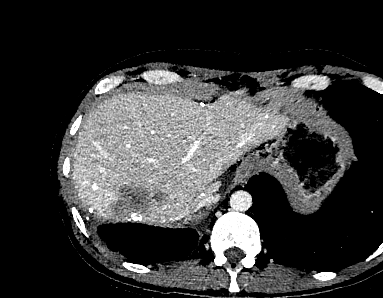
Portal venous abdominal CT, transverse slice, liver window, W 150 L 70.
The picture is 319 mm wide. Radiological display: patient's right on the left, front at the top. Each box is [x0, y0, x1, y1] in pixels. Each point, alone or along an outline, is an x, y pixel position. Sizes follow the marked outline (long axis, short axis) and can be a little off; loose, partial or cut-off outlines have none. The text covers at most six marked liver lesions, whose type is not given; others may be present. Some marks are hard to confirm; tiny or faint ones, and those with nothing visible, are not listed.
This slice shows a hypoattenuating lesion in the right lobe, posteriorly, about 43 by 29 mm. Its attenuation is about 65 HU; the adjacent liver is about 90 HU. Outline: 126,185 141,185 148,188 151,191 160,191 164,194 164,198 161,202 155,203 152,206 150,213 147,217 142,218 139,216 132,216 125,218 122,216 115,206 114,202 116,200 117,191 121,187.